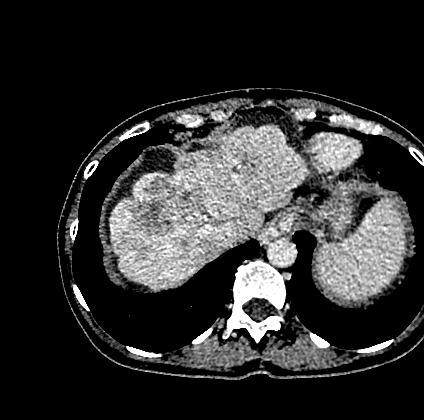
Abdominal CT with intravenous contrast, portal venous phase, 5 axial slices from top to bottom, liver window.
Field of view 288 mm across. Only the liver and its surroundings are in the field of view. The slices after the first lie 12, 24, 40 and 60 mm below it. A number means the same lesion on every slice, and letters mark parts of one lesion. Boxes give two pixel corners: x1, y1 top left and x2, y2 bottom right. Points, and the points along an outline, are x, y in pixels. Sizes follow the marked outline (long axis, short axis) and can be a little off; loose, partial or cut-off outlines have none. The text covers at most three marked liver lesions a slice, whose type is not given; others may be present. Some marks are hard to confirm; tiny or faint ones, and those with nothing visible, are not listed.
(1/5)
(1) A hypoattenuating lesion is seen mostly in the right hepatic lobe. Its attenuation is about 80 HU; the adjacent liver is about 100 HU. It shows heterogeneous contrast enhancement, from about 50 to 110 HU. It lies at (168, 200).
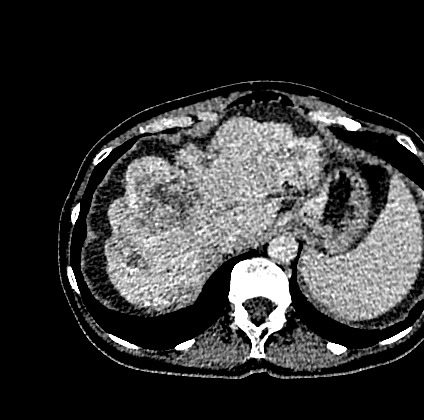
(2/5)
(1) A large hypoattenuating lesion is seen mainly in the right lobe. It measures about 75 HU against about 95 HU in the liver around it. It enhances unevenly, from about 40 to 110 HU. It lies at (162, 198).
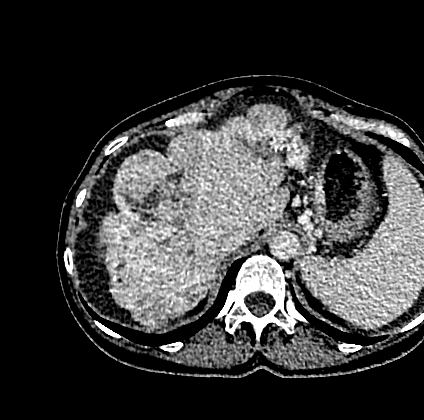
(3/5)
At least two marked liver lesions are seen on this slice. (1) Large lobulated faintly hypoattenuating mass lesion mostly in the right hepatic lobe, at (155, 192). (2) Hypoattenuating lesion in the right hepatic lobe, at (192, 296). Lesion 1 measures about 80 HU against about 95 HU in the liver around it. It is partially enhancing, ranging from about 35 to 110 HU.
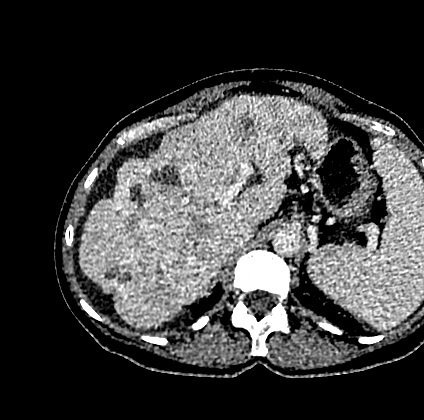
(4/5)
Three focal liver lesions are marked on this slice. (1) Hypoattenuating lesion, mainly in the right lobe, at (163, 180). (3) Hypoattenuating focal lesion, in the left liver lobe, at (247, 130). (4) 17 x 9 mm hypoattenuating, poorly enhancing lesion in the right liver lobe, within x1=106 y1=268 x2=130 y2=282. Lesion 1 measures about 55 HU against about 95 HU in the liver around it. It is partially enhancing, ranging from about 25 to 100 HU.
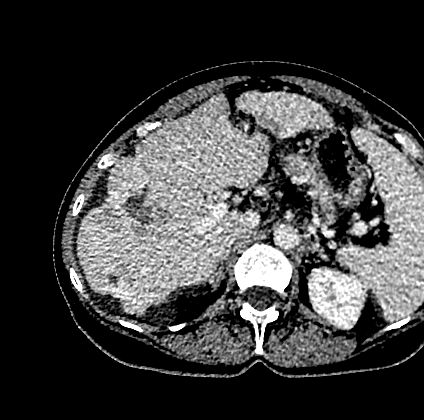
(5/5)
This slice shows three marked areas, which belong to two liver lesions. (1a) Hypoattenuating part, in the right lobe, at (147, 217). This slice passes near its lower end. (5) Hypoattenuating lesion, in the right hepatic lobe, at (113, 278). It is larger on the slices below. (1b) Hypoattenuating part, in the right liver lobe, at (111, 214). It is larger on the slices above. Part 1a measures about 70 HU against about 95 HU in the liver around it. It is partially enhancing, ranging from about 30 to 105 HU.
IMPRESSION: These slices show five marked liver lesions in both lobes.